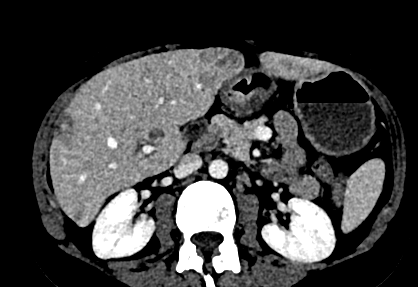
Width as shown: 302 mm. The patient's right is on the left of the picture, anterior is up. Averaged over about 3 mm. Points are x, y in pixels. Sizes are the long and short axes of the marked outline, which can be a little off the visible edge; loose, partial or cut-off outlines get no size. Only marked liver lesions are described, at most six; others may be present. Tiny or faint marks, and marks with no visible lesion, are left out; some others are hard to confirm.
CT of the upper abdomen, portal venous phase, transverse slice, narrow liver window (level 90, width 160 HU).
This slice shows at least four marked liver lesions. (1) 26 x 13 mm mildly hypoattenuating focal lesion in the left lobe, subcapsular, at (228, 59). (2) 19 x 14 mm ovoid hypoattenuating lesion in the right lobe, at (64, 129). (3) 11 x 10 mm hypoattenuating focal lesion in the liver, at (156, 135). (4) Hypoattenuating focal lesion, 3 mm, in the right lobe, toward the back, at (77, 216). At this size, lesion 4 is too small to characterize. Lesion 1's attenuation is about 85 HU; the adjacent liver is about 100 HU.